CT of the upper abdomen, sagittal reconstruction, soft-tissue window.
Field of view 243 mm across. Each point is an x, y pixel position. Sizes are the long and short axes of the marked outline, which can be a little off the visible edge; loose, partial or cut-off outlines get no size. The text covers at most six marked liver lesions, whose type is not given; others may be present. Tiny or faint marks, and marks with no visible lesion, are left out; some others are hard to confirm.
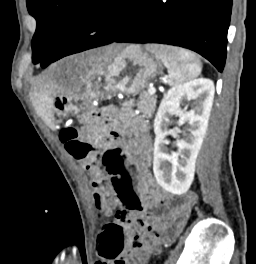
- Findings: A hypoattenuating mass lesion is seen in the left hepatic lobe; it measures about 53 x 36 mm on this plane.
- Appearance: Its attenuation is about 60 HU; the adjacent liver is about 90 HU.
- Impression: Hypoattenuating mass lesion, 5.3 cm, in the left hepatic lobe.